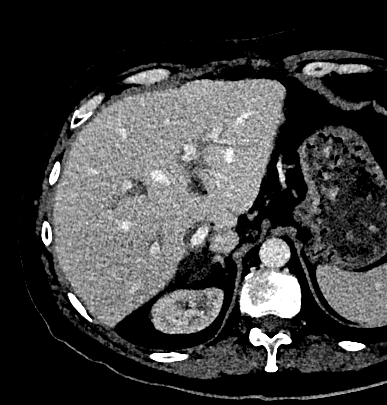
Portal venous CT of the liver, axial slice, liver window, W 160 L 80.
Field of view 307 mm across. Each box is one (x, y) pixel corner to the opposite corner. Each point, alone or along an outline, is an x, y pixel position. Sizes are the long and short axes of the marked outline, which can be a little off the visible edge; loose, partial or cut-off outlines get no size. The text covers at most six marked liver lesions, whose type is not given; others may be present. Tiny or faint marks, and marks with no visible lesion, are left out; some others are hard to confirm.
No liver lesion is outlined on this slice. The liver measures about 95 HU.